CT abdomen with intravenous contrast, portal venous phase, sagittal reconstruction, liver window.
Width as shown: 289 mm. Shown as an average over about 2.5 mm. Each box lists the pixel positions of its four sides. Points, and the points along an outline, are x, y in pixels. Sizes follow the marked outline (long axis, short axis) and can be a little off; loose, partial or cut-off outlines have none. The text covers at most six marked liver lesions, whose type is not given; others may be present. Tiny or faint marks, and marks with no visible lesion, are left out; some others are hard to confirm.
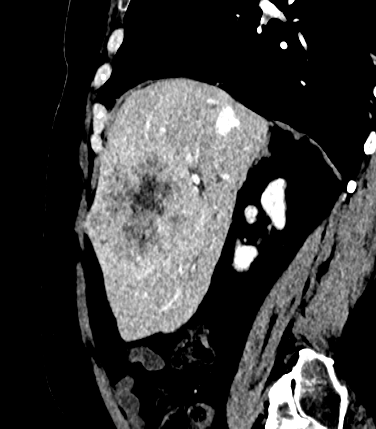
Large hypoattenuating mass lesion in the liver. It measures about 70 HU against about 100 HU in the liver around it. It enhances only in part, measuring from about 25 to 95 HU. Its outline is notched, as when neighboring lesions touch. It lies at (139, 208).